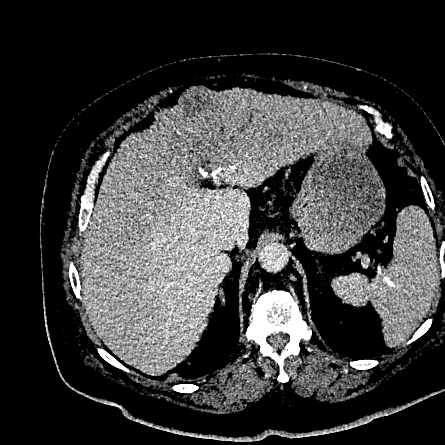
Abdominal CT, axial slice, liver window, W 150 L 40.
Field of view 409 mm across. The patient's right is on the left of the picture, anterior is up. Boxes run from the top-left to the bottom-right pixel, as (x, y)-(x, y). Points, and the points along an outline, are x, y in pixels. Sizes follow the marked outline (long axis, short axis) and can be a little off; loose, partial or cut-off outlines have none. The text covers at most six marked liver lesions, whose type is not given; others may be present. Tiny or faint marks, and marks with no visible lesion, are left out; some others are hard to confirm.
Round focal lesion in the liver, subcapsular, about 27 x 25 mm. It lies within (181, 88)-(209, 115).